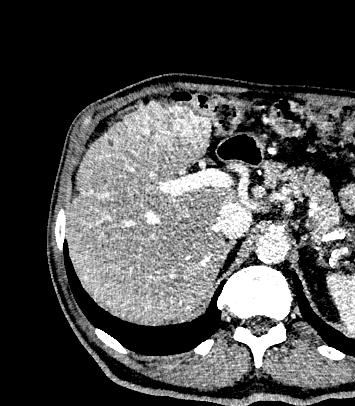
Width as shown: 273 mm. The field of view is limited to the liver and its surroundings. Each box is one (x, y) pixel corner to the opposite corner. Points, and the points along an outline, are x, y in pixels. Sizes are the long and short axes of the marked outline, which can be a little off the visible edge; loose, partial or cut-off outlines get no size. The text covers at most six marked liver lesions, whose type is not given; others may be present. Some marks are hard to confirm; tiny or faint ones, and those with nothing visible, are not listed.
Portal venous CT of the liver, axial slice, liver window.
- Findings: There is a lesion in the liver.
- Position: (167, 119).
- Impression: Lesion in the liver on this slice.